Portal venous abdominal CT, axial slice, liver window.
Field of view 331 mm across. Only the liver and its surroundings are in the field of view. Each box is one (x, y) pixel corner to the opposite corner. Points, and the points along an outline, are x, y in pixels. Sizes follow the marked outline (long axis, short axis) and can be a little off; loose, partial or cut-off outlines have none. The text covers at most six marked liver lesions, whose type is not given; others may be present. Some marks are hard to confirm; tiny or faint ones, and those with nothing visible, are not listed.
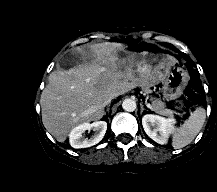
Description: This slice shows two marked areas that join into one lesion outside it. (1a) Large lobulated hypoattenuating part, in the left hepatic lobe, at (124, 60). (1b) Hypoattenuating, poorly enhancing part, 5.8 x 2.7 cm, in the liver, outline 84,47 88,47 94,52 94,54 95,55 94,56 94,59 90,63 88,64 79,64 77,66 72,67 69,69 63,69 60,67 58,63 58,56 62,54 64,54 66,52 68,52 69,51 81,51. Part 1a's attenuation is about 75 HU; the adjacent liver is about 100 HU. It could be a cluster of lesions or two adjacent lesions that have merged.